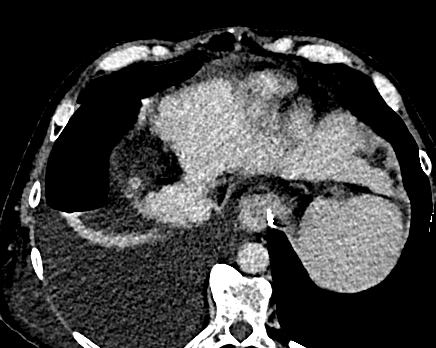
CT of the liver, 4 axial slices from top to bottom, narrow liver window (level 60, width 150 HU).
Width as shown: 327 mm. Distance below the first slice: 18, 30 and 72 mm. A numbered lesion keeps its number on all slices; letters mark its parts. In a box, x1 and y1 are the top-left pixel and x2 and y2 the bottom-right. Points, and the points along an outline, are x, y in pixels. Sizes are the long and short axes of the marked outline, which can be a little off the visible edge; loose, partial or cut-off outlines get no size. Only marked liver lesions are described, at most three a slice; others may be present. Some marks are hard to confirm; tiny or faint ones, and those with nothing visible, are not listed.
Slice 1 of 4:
No liver lesion is outlined on this slice.
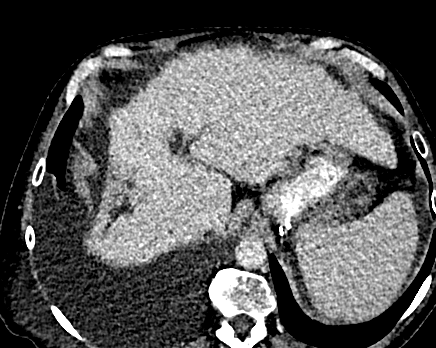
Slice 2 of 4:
(1) There is a hypoattenuating lesion in the right lobe. It is hypoattenuating to the liver parenchyma by about 20 HU (70 versus 90 HU). Its attenuation is heterogeneous, from about 15 to 95 HU. Position: (123, 176).
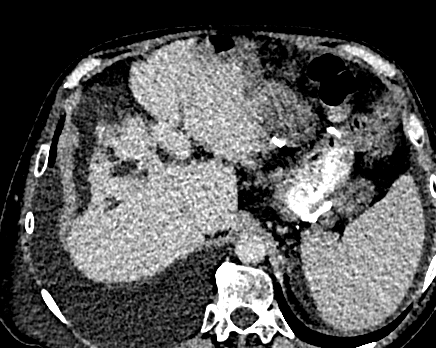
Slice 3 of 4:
(1) A heterogeneous mass lesion is seen in the right liver lobe. Its attenuation is heterogeneous, from about 15 to 105 HU. Location on the image: (114, 170).
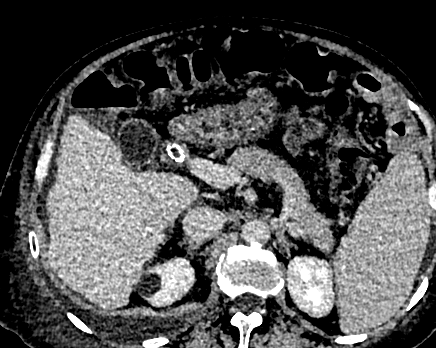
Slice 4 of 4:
No liver lesion is outlined on this slice.
Conclusion: These slices show one marked liver lesion in the right lobe.